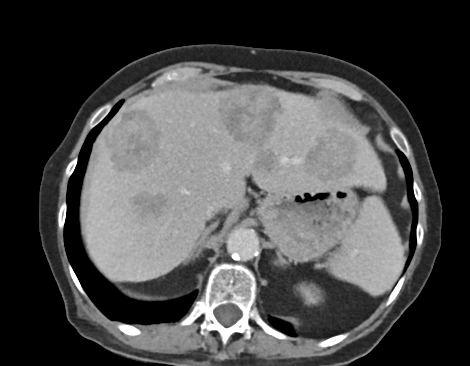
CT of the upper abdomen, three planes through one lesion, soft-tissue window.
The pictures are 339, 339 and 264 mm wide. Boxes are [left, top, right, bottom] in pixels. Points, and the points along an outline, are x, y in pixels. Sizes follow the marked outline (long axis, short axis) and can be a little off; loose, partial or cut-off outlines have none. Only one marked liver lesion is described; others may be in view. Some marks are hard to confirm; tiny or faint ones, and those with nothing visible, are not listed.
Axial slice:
A round hypoattenuating lesion is seen in the liver; it measures about 4.7 x 4.0 cm on this slice. Its attenuation is about 80 HU; the adjacent liver is about 105 HU. Location on the image: [104, 111, 160, 171].
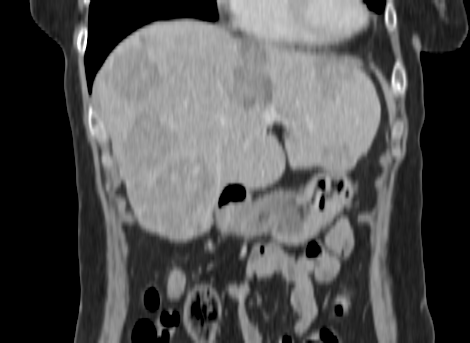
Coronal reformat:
4.9 x 4.0 cm. Location on the image: [104, 38, 159, 103].
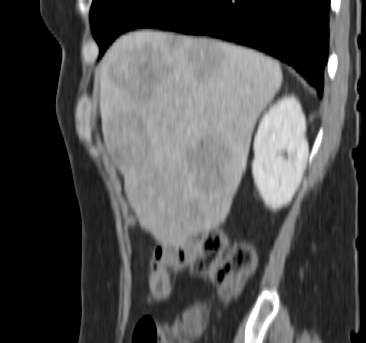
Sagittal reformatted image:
4.5 x 4.3 cm. Its bounding box is [111, 42, 172, 103].
Impression: The lesion is 4.1 x 4.5 x 5.0 cm in extent (transverse x anteroposterior x craniocaudal), about 36 mL.